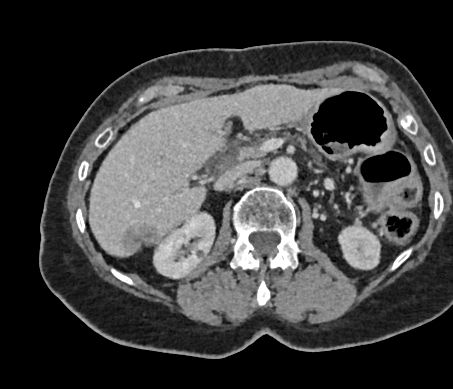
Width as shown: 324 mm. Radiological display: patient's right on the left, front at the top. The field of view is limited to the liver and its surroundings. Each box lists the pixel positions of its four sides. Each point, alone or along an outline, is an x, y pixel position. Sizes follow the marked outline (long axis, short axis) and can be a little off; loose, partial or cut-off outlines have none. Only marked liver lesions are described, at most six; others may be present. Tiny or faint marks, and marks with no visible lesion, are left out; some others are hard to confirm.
CT of the upper abdomen, portal venous phase, transverse slice, soft-tissue window.
{"findings": "A hypoattenuating focal lesion is seen in the right hepatic lobe, abutting the liver capsule; it measures about 2.7 x 1.9 cm on this slice.", "appearance": "It is hypoattenuating to the liver parenchyma by about 45 HU (60 versus 105 HU). It enhances only in part, measuring from about 20 to 80 HU.", "position": "Its edge follows (142, 225) (147, 225) (154, 228) (157, 233) (157, 240) (149, 247) (131, 252) (125, 251) (122, 246) (122, 237) (124, 232) (130, 227) (137, 227).", "impression": "Hypoattenuating focal lesion in the right hepatic lobe, 2.7 cm on this slice."}